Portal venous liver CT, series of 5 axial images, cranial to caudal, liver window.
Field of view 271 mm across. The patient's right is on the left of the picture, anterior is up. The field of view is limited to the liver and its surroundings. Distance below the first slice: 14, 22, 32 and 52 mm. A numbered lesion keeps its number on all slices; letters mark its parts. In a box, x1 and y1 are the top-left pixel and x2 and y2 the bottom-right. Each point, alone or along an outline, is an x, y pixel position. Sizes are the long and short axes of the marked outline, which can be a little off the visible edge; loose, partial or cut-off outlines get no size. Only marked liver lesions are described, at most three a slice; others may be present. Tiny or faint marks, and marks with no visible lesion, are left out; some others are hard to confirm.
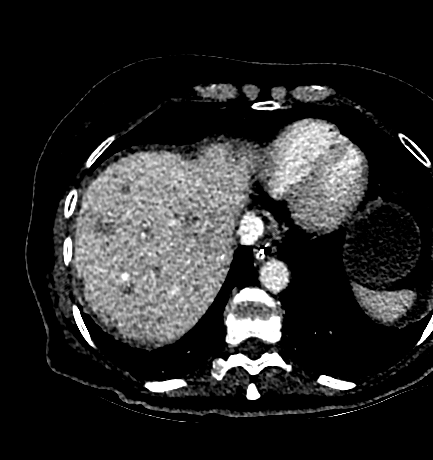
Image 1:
This slice shows three marked liver lesions. (1) Hypoattenuating lesion, in the liver, at (192, 221). This slice passes near its upper end. (2) Hypoattenuating lesion, in the right liver lobe, at (104, 227). It is larger on the slices below. (3) Hypoattenuating lesion, 0.4 cm, in the right hepatic lobe, within x1=123 y1=187 x2=128 y2=191. Lesion 3 is too small to characterize. Lesion 1's attenuation is about 100 HU; the adjacent liver is about 120 HU.
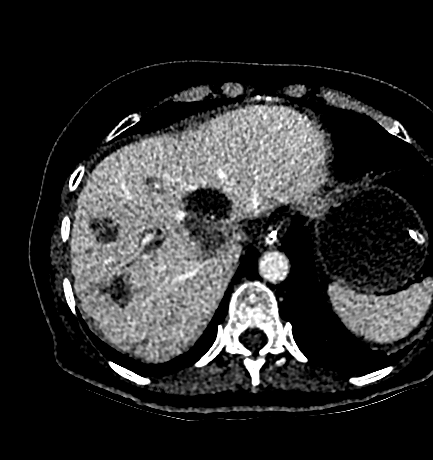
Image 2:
This slice shows four marked liver lesions. (1) Ovoid hypoattenuating mass lesion, 4.3 x 3.0 cm, in the liver, within x1=183 y1=188 x2=230 y2=256. (4) Hypoattenuating lesion, 2.2 x 2.1 cm, in the right lobe, toward the back, within x1=100 y1=273 x2=133 y2=307. (2) Poorly enhancing, hypoattenuating focal lesion, 2.0 x 1.6 cm, in the right liver lobe, within x1=89 y1=216 x2=119 y2=242. Lesion 1's attenuation is about 45 HU; the adjacent liver is about 125 HU. It enhances only in part.
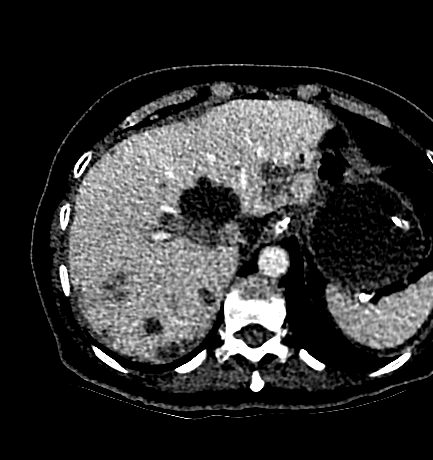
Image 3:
Six focal liver lesions are marked on this slice. (1) Hypoattenuating mass lesion, 5.1 x 4.6 cm, in the liver, within x1=160 y1=178 x2=239 y2=250. (5) 2.3 x 1.8 cm hypoattenuating focal lesion mostly in the left hepatic lobe, within x1=261 y1=162 x2=289 y2=198. (4) 1.9 x 1.6 cm round hypoattenuating focal lesion in the right lobe, within x1=103 y1=272 x2=128 y2=301. Lesion 1's attenuation is about 35 HU; the adjacent liver is about 130 HU. It enhances only in part.
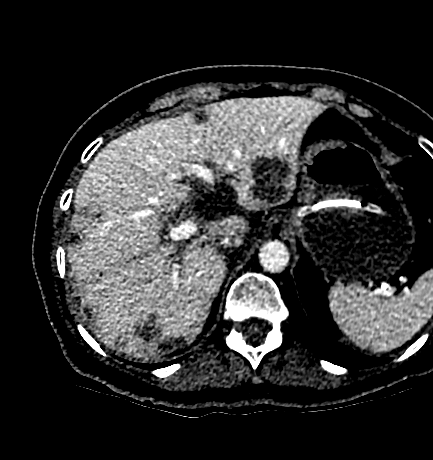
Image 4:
This slice shows seven marked liver lesions. (1) Hypoattenuating lesion, in the liver, at (210, 203). (5) 3.1 x 3.0 cm poorly enhancing, hypoattenuating lesion in the liver, within x1=251 y1=157 x2=292 y2=203. (6) Hypoattenuating focal lesion, 1.8 x 1.7 cm, in the right lobe, toward the back, within x1=135 y1=314 x2=161 y2=341.
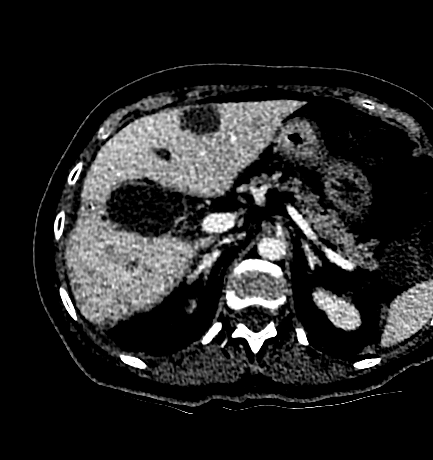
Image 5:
(7) This slice shows a hypoattenuating focal lesion in the liver, about 2.6 x 2.1 cm. Its attenuation is about 40 HU; the adjacent liver is about 135 HU. Its margin is well defined. It lies within x1=180 y1=103 x2=219 y2=135.
Impression: More than 15 liver lesions are marked in the scan.